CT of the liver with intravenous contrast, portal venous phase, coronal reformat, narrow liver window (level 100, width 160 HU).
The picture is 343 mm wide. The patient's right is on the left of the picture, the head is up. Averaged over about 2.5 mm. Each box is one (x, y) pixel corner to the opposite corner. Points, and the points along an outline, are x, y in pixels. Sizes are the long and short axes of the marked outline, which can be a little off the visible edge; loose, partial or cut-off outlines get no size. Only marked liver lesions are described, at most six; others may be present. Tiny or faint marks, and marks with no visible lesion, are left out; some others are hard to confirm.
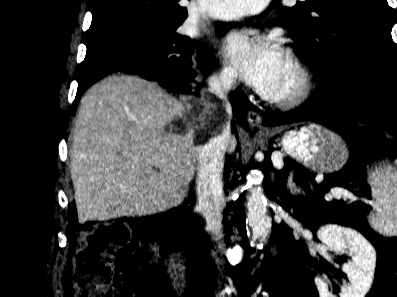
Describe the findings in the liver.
There is a lobulated poorly enhancing, hypoattenuating mass lesion in the liver.
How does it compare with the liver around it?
Its attenuation is about 55 HU; the adjacent liver is about 110 HU. Its outline is notched, as when neighboring lesions touch.
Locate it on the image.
It lies at (201, 113).